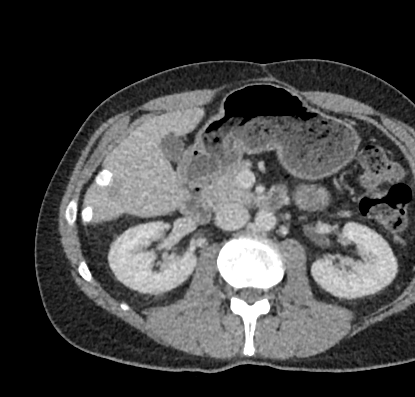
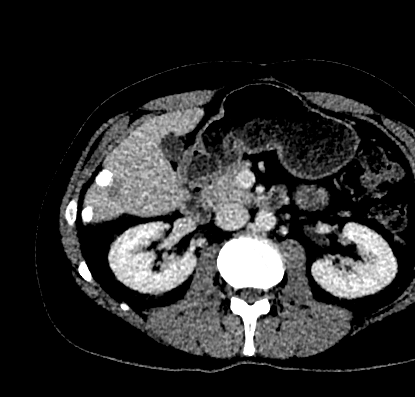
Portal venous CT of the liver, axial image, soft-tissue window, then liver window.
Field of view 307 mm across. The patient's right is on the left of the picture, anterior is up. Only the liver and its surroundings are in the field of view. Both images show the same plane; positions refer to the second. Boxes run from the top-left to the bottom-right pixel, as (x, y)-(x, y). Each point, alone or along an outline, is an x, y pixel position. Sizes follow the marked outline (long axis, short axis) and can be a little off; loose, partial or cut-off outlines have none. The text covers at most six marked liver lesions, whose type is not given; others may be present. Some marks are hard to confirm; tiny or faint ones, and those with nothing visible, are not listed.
Two focal liver lesions are marked on this slice. (1) Hypoattenuating lesion in the right lobe, at (113, 189). (2) Markedly hyperattenuating focal lesion, 0.7 cm, in the right hepatic lobe, subcapsular, within (84, 210)-(91, 218). Lesion 2 is too small to characterize. Lesion 1's attenuation is about 75 HU; the adjacent liver is about 105 HU. A markedly hyperattenuating focus of over 300 HU lies within it at (106, 177).